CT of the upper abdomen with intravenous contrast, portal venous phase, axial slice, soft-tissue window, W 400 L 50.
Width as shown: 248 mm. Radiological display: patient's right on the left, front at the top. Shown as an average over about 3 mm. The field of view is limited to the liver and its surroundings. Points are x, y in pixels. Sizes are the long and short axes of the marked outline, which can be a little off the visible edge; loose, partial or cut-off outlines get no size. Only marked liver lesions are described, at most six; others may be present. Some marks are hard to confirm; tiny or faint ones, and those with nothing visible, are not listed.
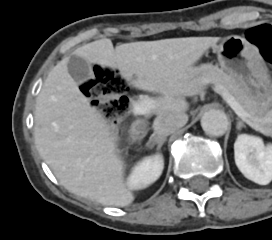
{"findings": "A hypoattenuating focal lesion is seen in the liver; it measures about 0.4 cm on this slice. At this size it is too small to characterize.", "position": "(134, 75).", "impression": "Hypoattenuating focal lesion, 4 mm, in the liver."}